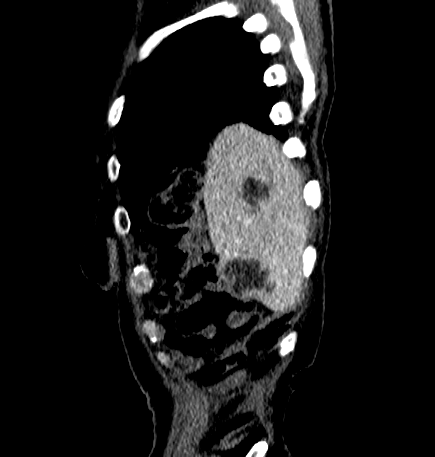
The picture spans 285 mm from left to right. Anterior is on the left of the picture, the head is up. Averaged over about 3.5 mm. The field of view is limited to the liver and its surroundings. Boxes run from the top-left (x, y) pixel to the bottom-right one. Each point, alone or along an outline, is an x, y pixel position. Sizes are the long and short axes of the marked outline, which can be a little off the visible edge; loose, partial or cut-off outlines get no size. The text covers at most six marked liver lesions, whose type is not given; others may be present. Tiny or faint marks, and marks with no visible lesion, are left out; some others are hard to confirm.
Liver CT with intravenous contrast, portal venous phase, sagittal reconstruction, narrow liver window (level 80, width 160 HU).
Findings: This plane shows two marked liver lesions. (1) Oval hypoattenuating lesion, 35 x 26 mm, in the right lobe, outline 234,258 254,258 259,261 267,271 268,282 273,286 271,291 253,289 252,291 244,292 243,294 237,294 234,292 224,274 225,264 227,261 233,260. (2) Rounded hypoattenuating, poorly enhancing lesion, 21 x 20 mm, in the right liver lobe, outline 248,176 264,180 270,186 267,198 255,207 248,205 240,196 242,182 245,177. Lesion 1 is hypoattenuating to the liver parenchyma by about 70 HU (30 versus 100 HU).
Impression: Two liver lesions in the right lobe, the largest 3.5 cm on this plane.